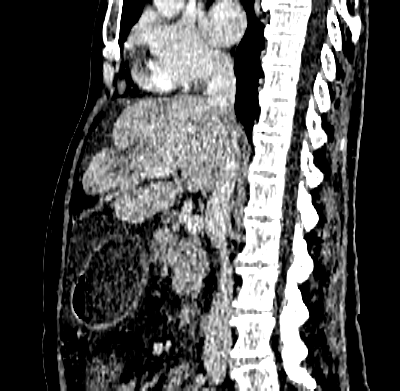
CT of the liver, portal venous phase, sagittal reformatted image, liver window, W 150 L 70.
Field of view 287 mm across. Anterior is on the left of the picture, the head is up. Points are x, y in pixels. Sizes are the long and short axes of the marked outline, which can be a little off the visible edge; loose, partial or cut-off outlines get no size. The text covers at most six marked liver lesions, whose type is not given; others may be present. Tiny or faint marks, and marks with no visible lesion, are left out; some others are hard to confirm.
FINDINGS: There is a lobulated hypoattenuating lesion in the left hepatic lobe. It measures about 65 HU against about 90 HU in the liver around it. It may consist of adjoining lesions. Position: (124, 162).
Conclusion: Lobulated hypoattenuating lesion in the left hepatic lobe.